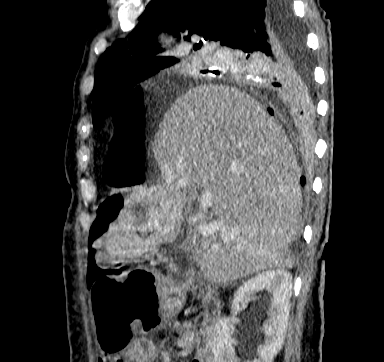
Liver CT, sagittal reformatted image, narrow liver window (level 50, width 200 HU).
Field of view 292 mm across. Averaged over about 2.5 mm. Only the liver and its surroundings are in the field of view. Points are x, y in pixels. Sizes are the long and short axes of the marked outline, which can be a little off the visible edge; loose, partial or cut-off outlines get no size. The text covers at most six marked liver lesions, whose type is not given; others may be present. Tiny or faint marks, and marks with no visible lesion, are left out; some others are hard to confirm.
{"findings": "This plane shows a hypoattenuating lesion in the liver.", "appearance": "Its attenuation is about 45 HU; the adjacent liver is about 70 HU. It is heterogeneous, ranging from about 20 to 85 HU.", "position": "It lies at (143, 213).", "impression": "Hypoattenuating lesion in the liver."}